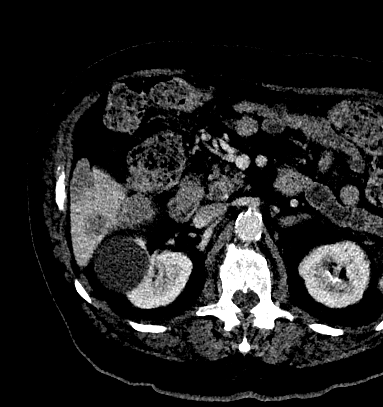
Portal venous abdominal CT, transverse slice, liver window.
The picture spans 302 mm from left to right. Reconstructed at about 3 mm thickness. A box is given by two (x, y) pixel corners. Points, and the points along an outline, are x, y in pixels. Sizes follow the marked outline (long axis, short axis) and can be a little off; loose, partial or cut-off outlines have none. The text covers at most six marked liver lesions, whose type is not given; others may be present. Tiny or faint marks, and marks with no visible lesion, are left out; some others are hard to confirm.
On this image: This slice shows three marked liver lesions. (1) Round focal lesion in the right hepatic lobe, at (139, 208). This slice passes near its lower end. (2) Hypoattenuating, poorly enhancing lesion, in the right liver lobe, at (84, 180). (3) Round hypoattenuating, poorly enhancing lesion, 2.0 x 1.8 cm, in the right hepatic lobe, within (84, 213)-(107, 235).
Summary: Three liver lesions in the right lobe on this slice.